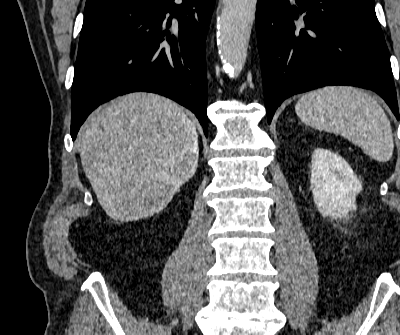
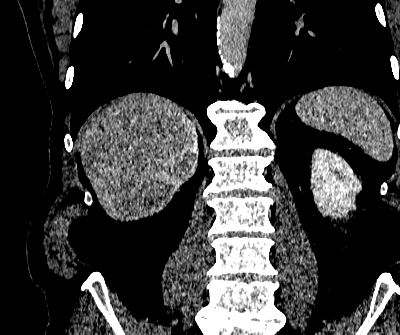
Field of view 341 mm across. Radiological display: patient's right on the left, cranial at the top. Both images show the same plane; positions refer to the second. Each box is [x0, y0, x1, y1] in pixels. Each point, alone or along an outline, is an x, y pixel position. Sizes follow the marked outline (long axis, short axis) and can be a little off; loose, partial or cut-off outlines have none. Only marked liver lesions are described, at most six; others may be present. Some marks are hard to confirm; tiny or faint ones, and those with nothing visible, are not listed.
CT abdomen with intravenous contrast, portal venous phase, coronal reformat, soft-tissue window, then liver window.
{"findings": "A large mass is seen in the right hepatic lobe.", "appearance": "It enhances unevenly, from about 50 to 110 HU.", "position": "(141, 147).", "impression": "Large mass in the right hepatic lobe."}